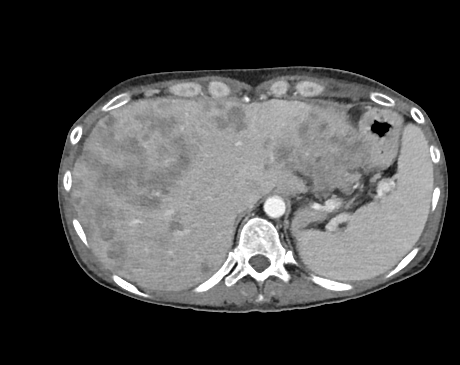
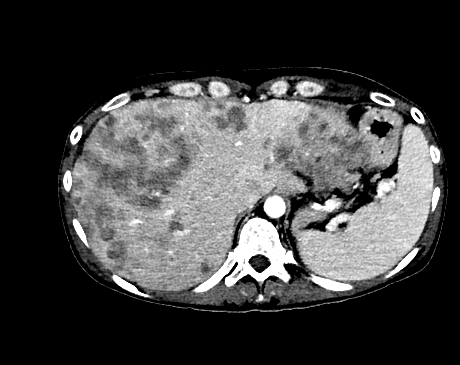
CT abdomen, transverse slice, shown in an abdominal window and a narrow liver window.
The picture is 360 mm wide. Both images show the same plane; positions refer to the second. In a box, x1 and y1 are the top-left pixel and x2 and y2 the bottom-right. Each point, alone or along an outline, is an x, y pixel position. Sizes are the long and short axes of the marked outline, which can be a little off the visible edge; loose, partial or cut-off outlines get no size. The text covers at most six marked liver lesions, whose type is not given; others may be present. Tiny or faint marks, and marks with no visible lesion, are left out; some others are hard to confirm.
At least five marked liver lesions are seen on this slice. (1) Hypoattenuating lesion mainly in the right lobe, 12.8 x 8.0 cm overall, within x1=84 y1=111 x2=196 y2=268. (2) Hypoattenuating lesion, 6.7 x 5.8 cm, mainly in the left lobe, within x1=274 y1=113 x2=358 y2=185. (3) 3.0 x 2.4 cm hypoattenuating mass lesion mainly in the left lobe, within x1=212 y1=103 x2=246 y2=132. (4) 1.3 x 1.1 cm hypoattenuating focal lesion in the right hepatic lobe, within x1=169 y1=216 x2=182 y2=230. (5) 0.8 cm hypoattenuating focal lesion in the liver, within x1=201 y1=263 x2=210 y2=272. Lesion 1's attenuation is about 80 HU; the adjacent liver is about 105 HU. It could be a cluster of lesions or two adjacent lesions that have merged.